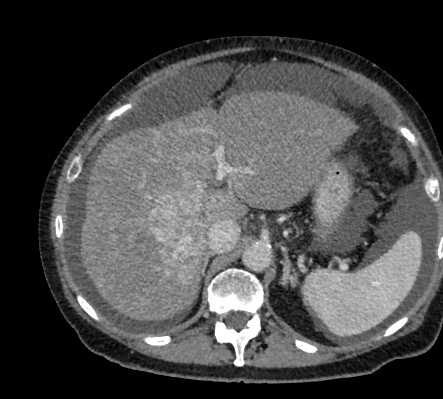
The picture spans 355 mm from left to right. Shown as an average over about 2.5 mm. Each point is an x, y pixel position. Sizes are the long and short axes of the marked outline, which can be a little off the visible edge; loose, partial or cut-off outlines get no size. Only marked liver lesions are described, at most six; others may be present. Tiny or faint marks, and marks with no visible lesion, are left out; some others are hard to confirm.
CT abdomen, axial image, abdominal window (level 60, width 360 HU).
FINDINGS: There is a hyperattenuating lesion mainly in the right lobe. This slice passes near its lower end. It is hyperattenuating to the liver parenchyma by about 20 HU (105 versus 85 HU). Its attenuation is heterogeneous, from about 75 to 135 HU. Position: (180, 231).
Summary: Hyperattenuating lesion mainly in the right lobe on this slice.